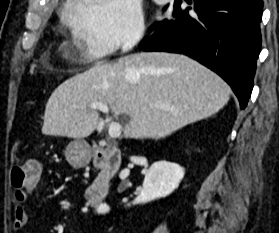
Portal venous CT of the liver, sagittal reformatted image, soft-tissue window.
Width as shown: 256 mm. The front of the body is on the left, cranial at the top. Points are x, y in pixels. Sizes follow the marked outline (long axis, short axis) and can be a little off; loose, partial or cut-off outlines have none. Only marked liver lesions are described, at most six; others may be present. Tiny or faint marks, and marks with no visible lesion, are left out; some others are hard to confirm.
Hypoattenuating lesion in the right liver lobe, about 1.3 x 1.2 cm. It measures about 10 HU against about 105 HU in the liver around it. It is well circumscribed. Location on the image: (124, 119).